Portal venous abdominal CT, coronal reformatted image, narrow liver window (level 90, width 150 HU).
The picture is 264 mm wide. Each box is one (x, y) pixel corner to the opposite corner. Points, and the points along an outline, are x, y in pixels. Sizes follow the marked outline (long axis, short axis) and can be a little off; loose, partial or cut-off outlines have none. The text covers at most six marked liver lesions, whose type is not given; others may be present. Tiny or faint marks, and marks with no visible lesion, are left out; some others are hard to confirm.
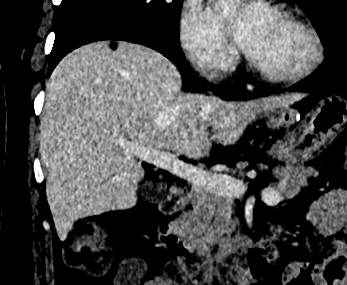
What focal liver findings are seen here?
This plane shows a hypoattenuating lesion in the right lobe, about 0.9 cm. It is too small to characterize.
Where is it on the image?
It lies within (109, 39) to (118, 50).